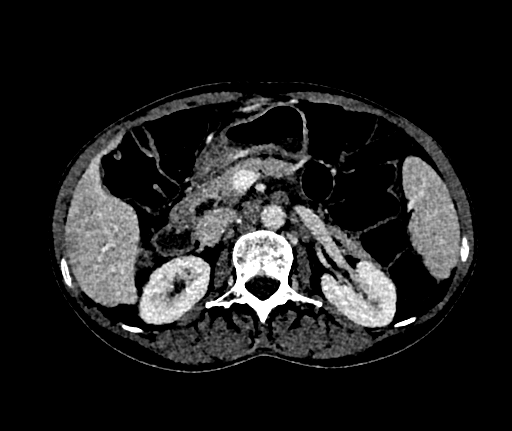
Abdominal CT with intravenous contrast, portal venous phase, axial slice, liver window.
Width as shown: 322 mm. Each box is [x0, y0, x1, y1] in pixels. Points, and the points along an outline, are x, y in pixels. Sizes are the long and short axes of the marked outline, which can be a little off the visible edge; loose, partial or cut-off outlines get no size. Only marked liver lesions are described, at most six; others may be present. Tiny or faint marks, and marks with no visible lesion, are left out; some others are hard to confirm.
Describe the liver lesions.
A hypoattenuating focal lesion is seen in the right liver lobe. It is larger on the slices above.
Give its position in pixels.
Position: (141, 259).